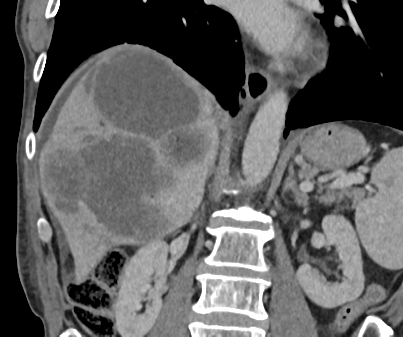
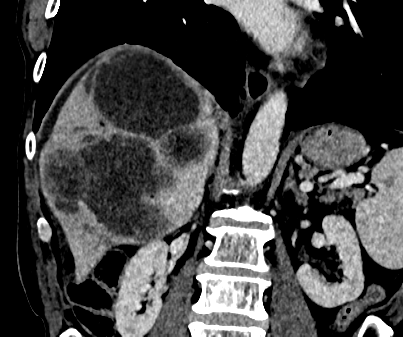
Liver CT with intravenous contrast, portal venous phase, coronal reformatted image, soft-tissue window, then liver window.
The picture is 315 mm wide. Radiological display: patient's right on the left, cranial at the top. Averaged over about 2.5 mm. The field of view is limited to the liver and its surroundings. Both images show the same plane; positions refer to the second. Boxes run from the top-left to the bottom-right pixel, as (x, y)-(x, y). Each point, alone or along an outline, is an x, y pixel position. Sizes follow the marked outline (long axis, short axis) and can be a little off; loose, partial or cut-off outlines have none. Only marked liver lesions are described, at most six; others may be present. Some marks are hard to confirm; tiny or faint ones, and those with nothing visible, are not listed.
Description: A large lobulated hypoattenuating mass is seen in the right liver lobe. It is hypoattenuating to the liver parenchyma by about 55 HU (30 versus 85 HU). It may consist of adjoining lesions. Position: (116, 177).
Impression: Large lobulated hypoattenuating mass in the right liver lobe on this plane.